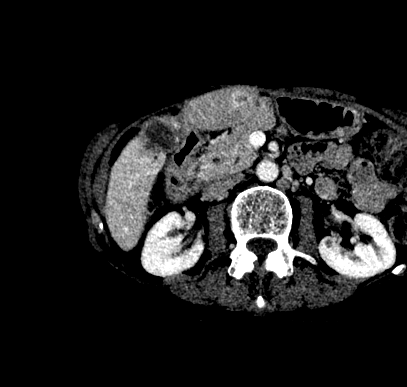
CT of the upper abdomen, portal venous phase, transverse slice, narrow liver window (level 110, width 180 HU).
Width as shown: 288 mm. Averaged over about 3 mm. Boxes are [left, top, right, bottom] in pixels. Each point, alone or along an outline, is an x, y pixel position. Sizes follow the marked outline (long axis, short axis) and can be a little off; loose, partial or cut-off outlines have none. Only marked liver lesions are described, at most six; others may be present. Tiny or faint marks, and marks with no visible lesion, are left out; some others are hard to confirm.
Description: This slice shows two marked liver lesions. (1) 3.2 x 2.5 cm hypoattenuating lesion mostly in the right hepatic lobe, abutting the liver capsule, outline 165,119 175,120 182,125 185,131 185,140 183,145 176,151 155,154 145,149 142,137 144,130 150,121. (2) Hypoattenuating focal lesion, in the left liver lobe, at (241, 99). It is larger on the slices above. Lesion 1's attenuation is about 60 HU; the adjacent liver is about 125 HU. It enhances only in part, measuring from about 35 to 105 HU.
Impression: Two liver lesions in both lobes, the largest 3.2 cm on this slice.